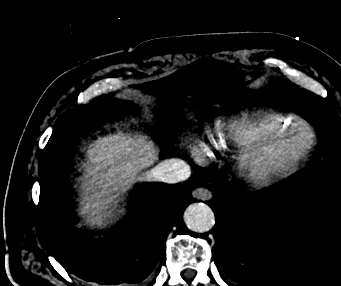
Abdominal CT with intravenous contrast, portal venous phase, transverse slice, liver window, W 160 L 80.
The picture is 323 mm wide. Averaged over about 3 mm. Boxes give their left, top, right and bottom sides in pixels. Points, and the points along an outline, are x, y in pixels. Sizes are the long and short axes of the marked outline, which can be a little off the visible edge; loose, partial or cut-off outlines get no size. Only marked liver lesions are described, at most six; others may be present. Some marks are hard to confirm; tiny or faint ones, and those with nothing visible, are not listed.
- Findings: A hypoattenuating focal lesion is seen in the right liver lobe, toward the back. It is larger on the slices below.
- Appearance: Its attenuation is about 45 HU; the adjacent liver is about 70 HU.
- Position: (114, 211).
- Impression: Hypoattenuating focal lesion in the right liver lobe on this slice.